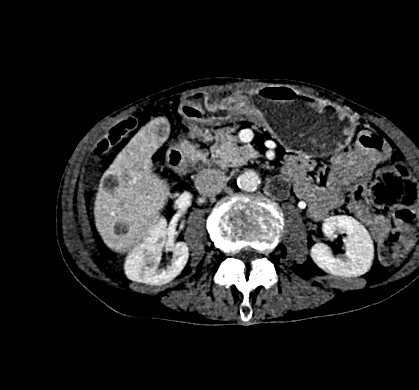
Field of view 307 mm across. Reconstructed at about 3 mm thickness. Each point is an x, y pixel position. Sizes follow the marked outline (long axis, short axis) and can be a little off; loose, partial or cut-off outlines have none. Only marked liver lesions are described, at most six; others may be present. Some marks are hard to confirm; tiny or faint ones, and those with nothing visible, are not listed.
CT of the upper abdomen, portal venous phase, axial slice, liver window, W 160 L 80.
{"findings": "This slice shows three marked liver lesions. (1) Rounded hypoattenuating, poorly enhancing lesion, 13 by 12 mm, in the right liver lobe, at (111, 183). (2) 11 by 10 mm hypoattenuating, poorly enhancing lesion in the right lobe, at (120, 228). (3) Hypoattenuating lesion in the liver, at (161, 129). This slice passes near its lower end.", "appearance": "Lesion 1 measures about 50 HU against about 100 HU in the liver around it.", "impression": "Three liver lesions, the largest 1.3 cm on this slice. All are hypoattenuating to the liver."}